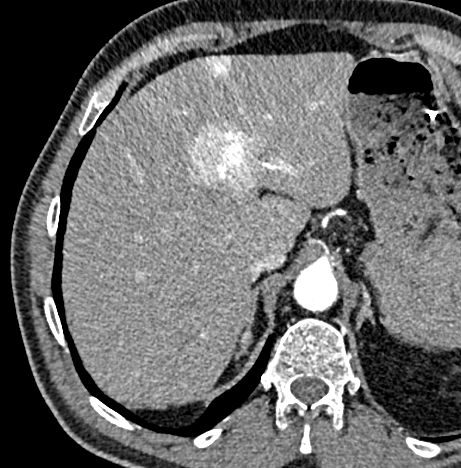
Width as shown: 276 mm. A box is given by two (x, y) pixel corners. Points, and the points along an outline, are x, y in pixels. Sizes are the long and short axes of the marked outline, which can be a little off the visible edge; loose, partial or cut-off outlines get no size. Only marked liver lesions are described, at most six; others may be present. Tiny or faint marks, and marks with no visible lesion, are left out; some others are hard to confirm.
Liver CT, axial image, soft-tissue window, W 400 L 50.
Two focal liver lesions are marked on this slice. (1) Hyperattenuating lesion, in the liver, at (215, 155). This slice passes near its lower end. (2) Round hyperattenuating lesion, 15 by 13 mm, in the left liver lobe, subcapsular, outline (214, 56) (225, 56) (230, 60) (230, 67) (225, 75) (213, 76) (208, 71) (208, 62). Lesion 1's attenuation is about 180 HU; the adjacent liver is about 105 HU. It is heterogeneous.